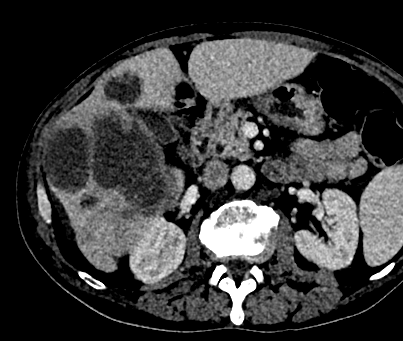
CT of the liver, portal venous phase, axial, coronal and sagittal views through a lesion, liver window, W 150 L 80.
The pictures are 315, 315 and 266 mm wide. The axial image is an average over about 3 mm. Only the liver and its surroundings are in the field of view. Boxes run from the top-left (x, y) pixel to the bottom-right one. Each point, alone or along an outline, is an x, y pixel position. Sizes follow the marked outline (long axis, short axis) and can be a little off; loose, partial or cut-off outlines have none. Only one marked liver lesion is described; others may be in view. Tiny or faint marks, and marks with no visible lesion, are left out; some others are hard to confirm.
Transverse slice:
This slice shows a rounded hypoattenuating mass lesion mostly in the right hepatic lobe, about 30 x 26 mm. It measures about 30 HU against about 85 HU in the liver around it. It is well defined. Outline: 124,72 135,74 138,76 141,82 140,94 138,98 131,104 122,104 110,99 106,96 104,92 105,83 110,78 118,76.
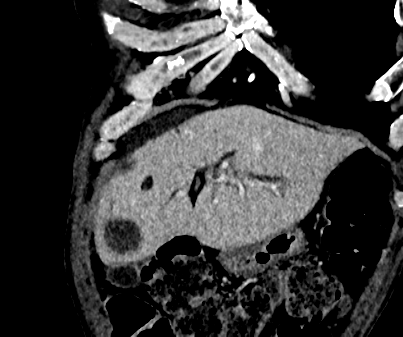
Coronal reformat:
33 x 28 mm. Its edge follows 111,219 128,219 134,221 139,229 141,236 140,245 137,250 126,252 125,254 118,254 107,245 104,237 104,228 107,221.
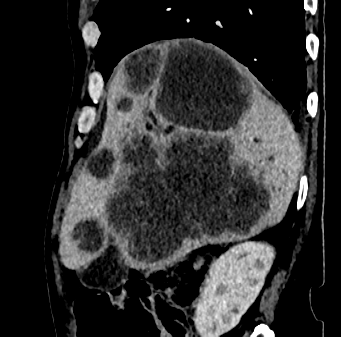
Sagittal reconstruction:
28 x 25 mm. Its edge follows 86,219 96,220 102,228 104,234 103,246 100,250 93,252 92,254 79,249 77,242 72,237 75,225 80,221.
Summary: The lesion has a longest axial diameter of 30 mm over all slices, spans 28 mm from top to bottom and holds about 11 mL.